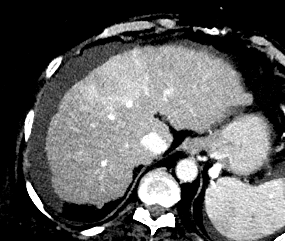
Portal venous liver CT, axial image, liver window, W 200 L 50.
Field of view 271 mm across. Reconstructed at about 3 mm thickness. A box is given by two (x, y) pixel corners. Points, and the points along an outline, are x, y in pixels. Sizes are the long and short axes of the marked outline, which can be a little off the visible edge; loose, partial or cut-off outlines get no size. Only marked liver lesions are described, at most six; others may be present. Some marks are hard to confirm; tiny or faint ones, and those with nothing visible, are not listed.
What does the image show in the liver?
This slice shows a large slightly hyperattenuating lesion in the liver.
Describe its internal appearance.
It is hyperattenuating to the liver parenchyma by about 15 HU (100 versus 85 HU).
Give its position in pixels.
It lies at (119, 82).